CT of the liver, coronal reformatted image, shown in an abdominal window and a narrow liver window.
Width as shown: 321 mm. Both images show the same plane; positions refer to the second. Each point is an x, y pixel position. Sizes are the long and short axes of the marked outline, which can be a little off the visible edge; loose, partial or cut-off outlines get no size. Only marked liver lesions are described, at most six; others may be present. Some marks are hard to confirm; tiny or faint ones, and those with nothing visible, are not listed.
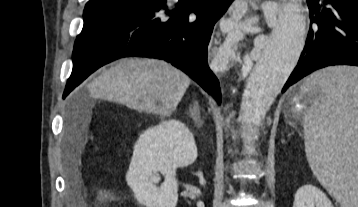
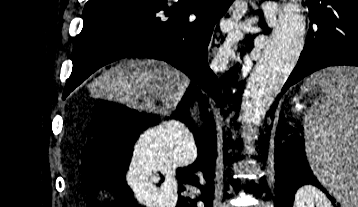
Findings: This plane shows a hypoattenuating focal lesion in the right hepatic lobe, about 9 mm. It is too small to characterize. It lies at (159, 103).
IMPRESSION: Hypoattenuating focal lesion in the right hepatic lobe, up to 9 mm here.